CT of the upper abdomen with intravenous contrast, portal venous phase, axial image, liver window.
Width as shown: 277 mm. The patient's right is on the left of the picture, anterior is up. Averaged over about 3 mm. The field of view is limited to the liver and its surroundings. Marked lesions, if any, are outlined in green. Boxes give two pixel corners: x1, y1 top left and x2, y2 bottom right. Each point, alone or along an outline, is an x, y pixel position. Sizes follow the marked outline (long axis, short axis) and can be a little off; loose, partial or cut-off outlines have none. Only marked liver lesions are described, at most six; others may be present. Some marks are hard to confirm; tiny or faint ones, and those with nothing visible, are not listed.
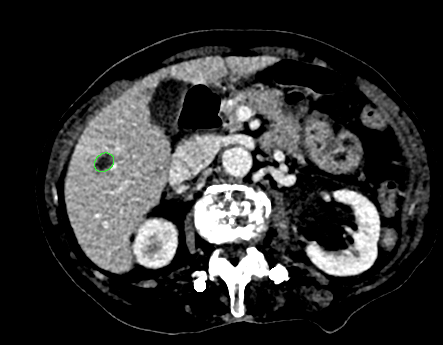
A hypoattenuating lesion is seen in the right liver lobe; it measures about 1.2 x 1.0 cm on this slice. Its attenuation is about 35 HU; the adjacent liver is about 110 HU. Its margin is well defined.